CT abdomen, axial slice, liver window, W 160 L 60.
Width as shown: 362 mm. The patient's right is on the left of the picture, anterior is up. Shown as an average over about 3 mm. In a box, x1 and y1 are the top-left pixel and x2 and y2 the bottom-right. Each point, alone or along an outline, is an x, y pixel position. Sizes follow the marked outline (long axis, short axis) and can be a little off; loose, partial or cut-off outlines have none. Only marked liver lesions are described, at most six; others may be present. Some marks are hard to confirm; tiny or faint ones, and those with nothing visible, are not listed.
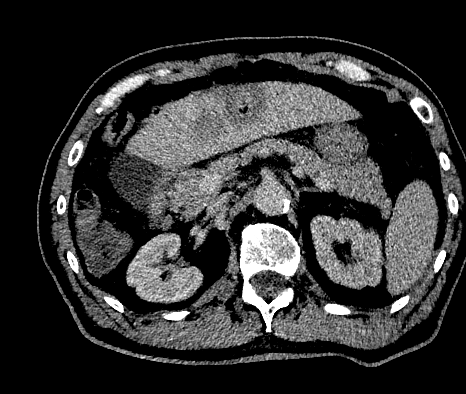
Large hypoattenuating mass lesion mostly in the left hepatic lobe, abutting the liver capsule. It is larger on the slices above. It is hypoattenuating to the liver parenchyma by about 25 HU (50 versus 75 HU). It could be a cluster of lesions or two adjacent lesions that have merged. Position: (242, 103).